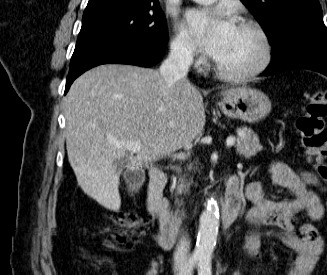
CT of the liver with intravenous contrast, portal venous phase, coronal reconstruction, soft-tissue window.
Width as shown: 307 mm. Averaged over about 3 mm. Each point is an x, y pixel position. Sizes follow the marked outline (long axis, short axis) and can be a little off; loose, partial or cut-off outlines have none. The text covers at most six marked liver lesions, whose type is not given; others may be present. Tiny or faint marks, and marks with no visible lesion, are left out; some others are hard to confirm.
There is an ovoid hypoattenuating lesion in the right hepatic lobe, measuring about 1.5 x 1.1 cm. It measures about 40 HU against about 95 HU in the liver around it. It is well circumscribed. Position: (118, 164).